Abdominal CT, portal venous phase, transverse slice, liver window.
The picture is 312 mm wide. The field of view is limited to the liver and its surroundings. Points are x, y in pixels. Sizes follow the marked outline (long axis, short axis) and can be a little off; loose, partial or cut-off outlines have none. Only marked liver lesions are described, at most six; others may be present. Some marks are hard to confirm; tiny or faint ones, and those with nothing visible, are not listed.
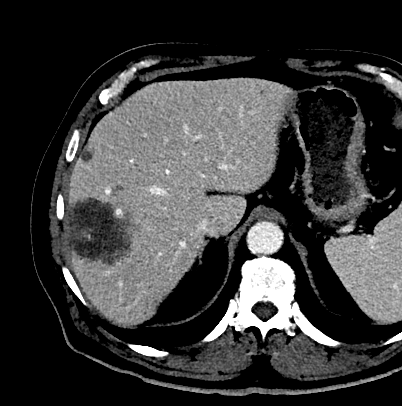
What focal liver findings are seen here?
This slice shows two marked liver lesions. (1) Poorly enhancing, hypoattenuating lesion, 56 by 46 mm, in the right lobe, at (93, 231). (2) Round hypoattenuating lesion, 10 by 9 mm, in the right hepatic lobe, at (86, 156).
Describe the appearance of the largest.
Lesion 1 is hypoattenuating to the liver parenchyma by about 55 HU (35 versus 90 HU).